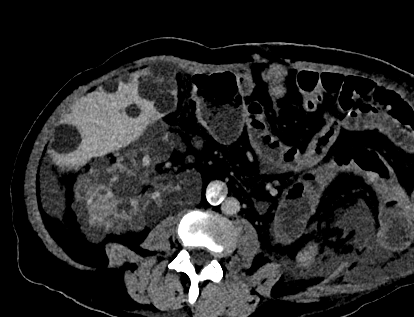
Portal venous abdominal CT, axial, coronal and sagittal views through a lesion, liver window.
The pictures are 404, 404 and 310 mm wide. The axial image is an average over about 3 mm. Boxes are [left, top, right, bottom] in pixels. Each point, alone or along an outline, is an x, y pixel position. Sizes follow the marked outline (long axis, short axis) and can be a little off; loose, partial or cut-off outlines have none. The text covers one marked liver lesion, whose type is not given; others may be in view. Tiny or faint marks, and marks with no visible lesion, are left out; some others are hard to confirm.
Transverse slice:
A round hypoattenuating lesion is seen in the right liver lobe; it measures about 32 x 30 mm on this slice. It measures about 5 HU against about 80 HU in the liver around it. It is well defined. It lies within [51, 124, 80, 153].
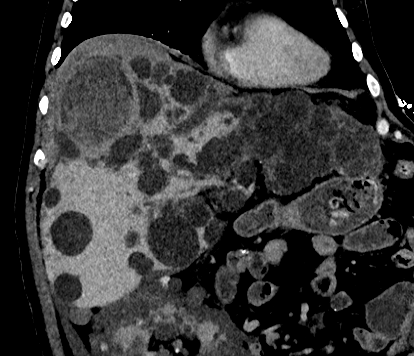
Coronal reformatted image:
31 x 30 mm. Its bounding box is [52, 272, 81, 302].
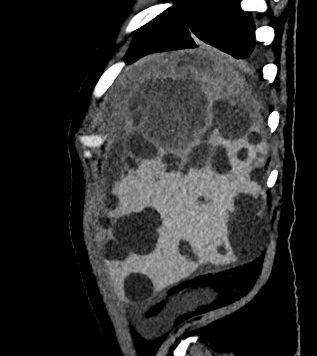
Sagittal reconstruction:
32 x 31 mm. Location on the image: [124, 272, 153, 302].
IMPRESSION: The lesion has a longest axial diameter of 32 mm over all slices, spans 30 mm from top to bottom and holds about 14 mL.